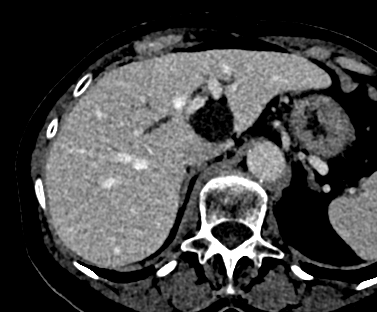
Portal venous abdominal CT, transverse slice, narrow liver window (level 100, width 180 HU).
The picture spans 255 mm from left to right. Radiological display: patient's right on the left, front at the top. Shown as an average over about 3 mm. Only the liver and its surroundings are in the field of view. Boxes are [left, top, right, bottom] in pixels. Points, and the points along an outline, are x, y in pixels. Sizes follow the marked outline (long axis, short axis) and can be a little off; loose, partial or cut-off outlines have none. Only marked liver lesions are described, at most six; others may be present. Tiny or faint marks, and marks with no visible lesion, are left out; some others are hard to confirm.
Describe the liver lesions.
A hypoattenuating lesion is seen in the liver; it measures about 3.0 x 2.6 cm on this slice.
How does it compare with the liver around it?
It is hypoattenuating to the liver parenchyma by about 105 HU (10 versus 115 HU). It is well circumscribed.
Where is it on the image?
Position: [190, 104, 232, 142].